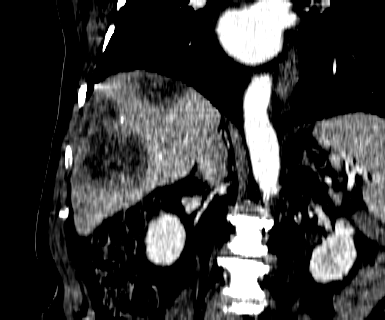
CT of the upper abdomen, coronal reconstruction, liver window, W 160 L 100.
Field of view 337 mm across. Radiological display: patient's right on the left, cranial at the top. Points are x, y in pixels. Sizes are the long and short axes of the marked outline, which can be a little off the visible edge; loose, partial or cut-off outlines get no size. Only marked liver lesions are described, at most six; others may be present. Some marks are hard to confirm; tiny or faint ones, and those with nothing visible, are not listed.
Two marked liver lesions are seen on this plane. (1) 88 x 70 mm hypoattenuating mass lesion in the right lobe, at (112, 158). (2) Hypoattenuating lesion in the right lobe, at (147, 87). Lesion 1 is hypoattenuating to the liver parenchyma by about 55 HU (50 versus 105 HU). It is heterogeneous, ranging from about 20 to 85 HU.